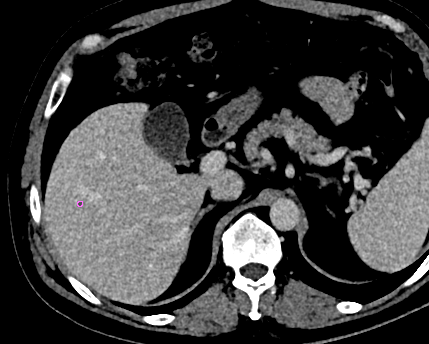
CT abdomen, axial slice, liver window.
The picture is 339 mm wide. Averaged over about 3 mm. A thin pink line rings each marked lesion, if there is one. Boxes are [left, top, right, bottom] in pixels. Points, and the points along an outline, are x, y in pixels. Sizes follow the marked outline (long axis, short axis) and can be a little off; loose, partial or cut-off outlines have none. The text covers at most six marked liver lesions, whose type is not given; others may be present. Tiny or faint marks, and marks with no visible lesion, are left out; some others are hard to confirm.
On this image: This slice shows a hypoattenuating lesion in the right liver lobe, about 0.3 cm. At this size it is too small to characterize.
IMPRESSION: Hypoattenuating lesion in the right liver lobe, up to 3 mm here.